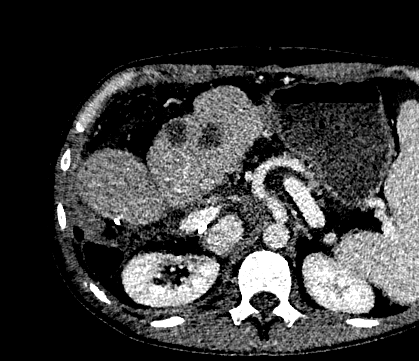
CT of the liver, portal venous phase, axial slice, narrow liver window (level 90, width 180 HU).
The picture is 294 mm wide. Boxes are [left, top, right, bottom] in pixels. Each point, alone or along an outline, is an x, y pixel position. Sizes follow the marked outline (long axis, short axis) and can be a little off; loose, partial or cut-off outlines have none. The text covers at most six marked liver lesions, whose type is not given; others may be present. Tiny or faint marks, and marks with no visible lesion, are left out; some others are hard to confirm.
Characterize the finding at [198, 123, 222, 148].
Round hypoattenuating focal lesion in the liver, about 1.9 x 1.7 cm. Its attenuation is about 40 HU; the adjacent liver is about 95 HU. Its margin is well defined.
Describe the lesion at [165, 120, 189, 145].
Round hypoattenuating, poorly enhancing focal lesion in the liver, subcapsular, about 1.9 x 1.7 cm. It measures about 35 HU against about 90 HU in the liver around it.